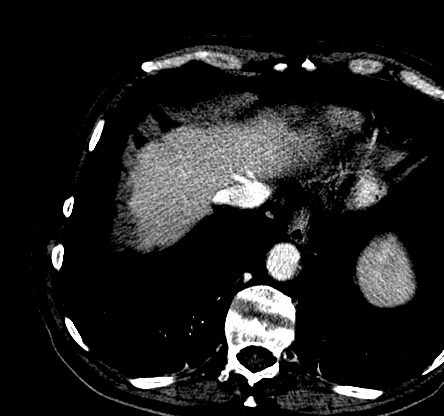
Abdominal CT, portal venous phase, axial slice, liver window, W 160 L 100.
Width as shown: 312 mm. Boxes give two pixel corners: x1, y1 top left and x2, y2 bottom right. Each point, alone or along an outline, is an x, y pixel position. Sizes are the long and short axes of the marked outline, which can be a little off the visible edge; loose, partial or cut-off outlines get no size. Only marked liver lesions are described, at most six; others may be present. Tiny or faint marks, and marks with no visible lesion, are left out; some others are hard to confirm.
There is a poorly enhancing, hypoattenuating lesion in the left lobe. This slice passes near its upper end. It measures about 50 HU against about 95 HU in the liver around it. Location on the image: (294, 117).